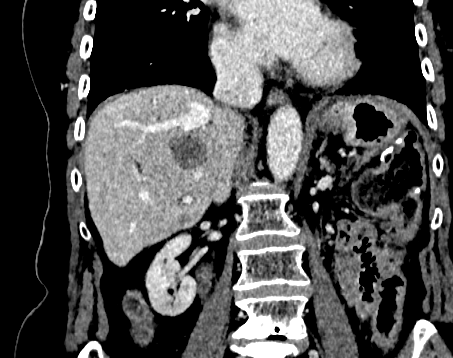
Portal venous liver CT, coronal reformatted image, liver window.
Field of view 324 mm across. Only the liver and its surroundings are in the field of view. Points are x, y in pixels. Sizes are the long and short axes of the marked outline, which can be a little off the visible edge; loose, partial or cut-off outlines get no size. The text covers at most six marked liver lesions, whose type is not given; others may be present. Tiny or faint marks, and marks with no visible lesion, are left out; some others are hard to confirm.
Hypoattenuating, poorly enhancing lesion in the right liver lobe, about 30 x 25 mm. It is hypoattenuating to the liver parenchyma by about 50 HU (55 versus 105 HU).